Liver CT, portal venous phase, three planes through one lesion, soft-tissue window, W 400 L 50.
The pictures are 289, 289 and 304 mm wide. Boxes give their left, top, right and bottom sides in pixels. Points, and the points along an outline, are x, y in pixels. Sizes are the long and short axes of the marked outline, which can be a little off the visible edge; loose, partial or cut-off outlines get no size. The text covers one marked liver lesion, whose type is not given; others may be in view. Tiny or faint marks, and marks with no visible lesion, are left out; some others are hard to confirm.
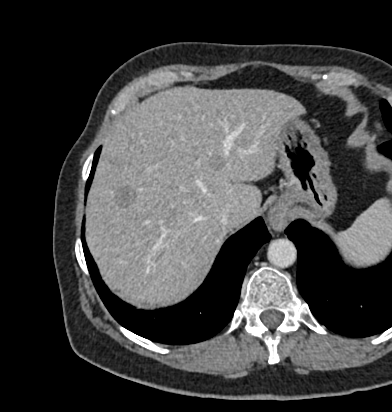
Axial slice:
There is a rounded hypoattenuating, poorly enhancing lesion in the right hepatic lobe, measuring about 1.7 x 1.6 cm. It measures about 55 HU against about 90 HU in the liver around it. It lies within left=114, top=186, right=136, bottom=207.
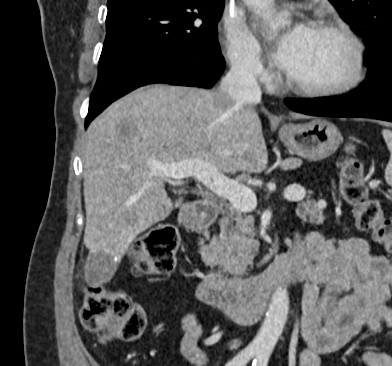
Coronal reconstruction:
1.9 x 1.7 cm. It lies within left=114, top=118, right=136, bottom=140.
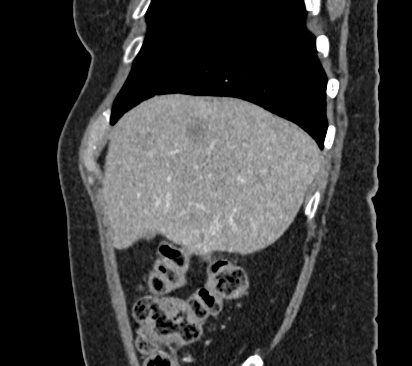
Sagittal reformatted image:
1.8 x 1.7 cm. It lies within left=186, top=118, right=207, bottom=141.
Summary: The lesion has a longest axial diameter of 17 mm over all slices, spans 18 mm from top to bottom and holds about 2.6 mL.